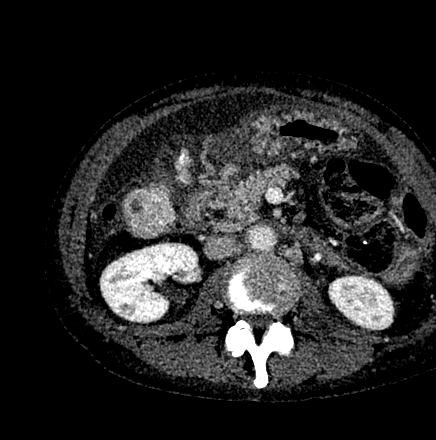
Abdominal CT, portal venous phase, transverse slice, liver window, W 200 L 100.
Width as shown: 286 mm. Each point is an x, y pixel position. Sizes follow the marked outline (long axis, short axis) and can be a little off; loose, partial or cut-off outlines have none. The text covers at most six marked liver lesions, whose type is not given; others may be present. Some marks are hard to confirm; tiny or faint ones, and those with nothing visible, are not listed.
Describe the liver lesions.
Hypoattenuating lesion in the right hepatic lobe, about 8 mm. It is too small to characterize.
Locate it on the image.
It lies at (135, 206).